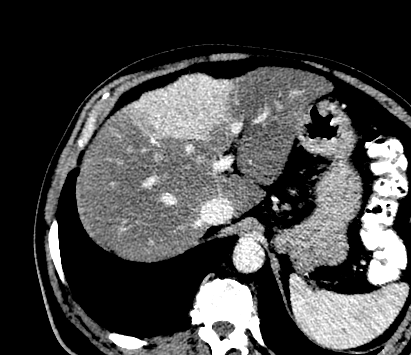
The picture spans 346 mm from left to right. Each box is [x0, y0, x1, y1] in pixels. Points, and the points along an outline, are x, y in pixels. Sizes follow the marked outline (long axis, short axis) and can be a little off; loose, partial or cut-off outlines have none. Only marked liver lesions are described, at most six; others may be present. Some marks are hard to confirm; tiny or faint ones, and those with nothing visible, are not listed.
CT of the liver, transverse slice, liver window, W 160 L 40.
FINDINGS: Mass in the left liver lobe, subcapsular. Location on the image: (196, 97).
Conclusion: Mass in the left liver lobe on this slice.